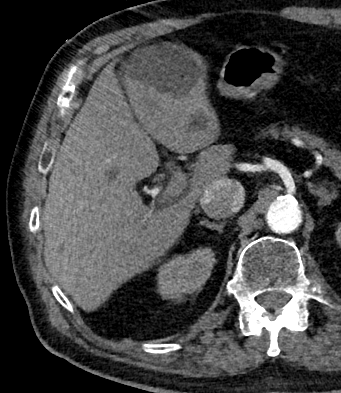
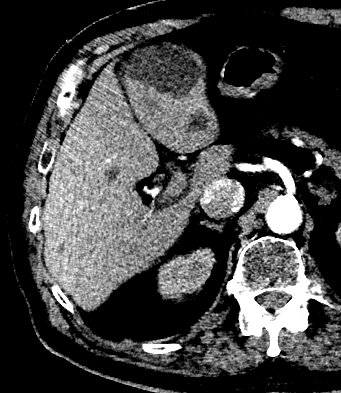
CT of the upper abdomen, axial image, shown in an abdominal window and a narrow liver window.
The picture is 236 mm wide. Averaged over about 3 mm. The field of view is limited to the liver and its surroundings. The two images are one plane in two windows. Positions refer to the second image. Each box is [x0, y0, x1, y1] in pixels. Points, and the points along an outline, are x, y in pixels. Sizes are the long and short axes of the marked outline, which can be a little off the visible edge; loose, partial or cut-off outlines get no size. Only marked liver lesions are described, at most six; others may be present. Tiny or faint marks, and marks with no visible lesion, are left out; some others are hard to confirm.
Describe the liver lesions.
This slice shows three marked areas, which belong to two liver lesions. (1a) 56 by 37 mm ovoid hypoattenuating part in the liver, outline 149,45 182,46 197,62 201,73 195,81 195,87 193,91 187,97 166,97 157,90 128,78 122,73 122,61 137,49. (1b) 16 by 13 mm hypoattenuating part in the liver, outline 197,112 202,112 208,118 208,124 206,128 202,130 189,130 188,123 190,117. (2) Hypoattenuating lesion, 8 mm, in the right lobe, outline 111,169 115,170 117,173 113,179 110,179 106,173.
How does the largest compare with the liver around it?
Part 1a is hypoattenuating to the liver parenchyma by about 45 HU (0 versus 45 HU).